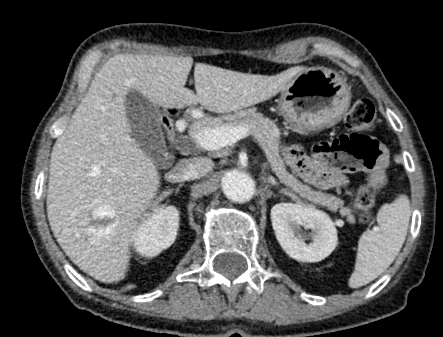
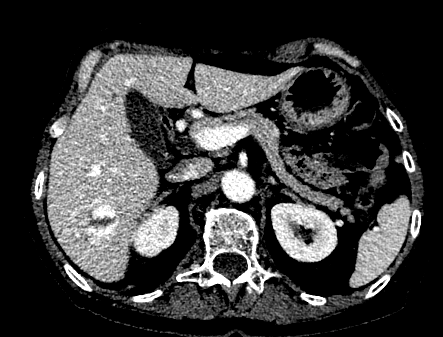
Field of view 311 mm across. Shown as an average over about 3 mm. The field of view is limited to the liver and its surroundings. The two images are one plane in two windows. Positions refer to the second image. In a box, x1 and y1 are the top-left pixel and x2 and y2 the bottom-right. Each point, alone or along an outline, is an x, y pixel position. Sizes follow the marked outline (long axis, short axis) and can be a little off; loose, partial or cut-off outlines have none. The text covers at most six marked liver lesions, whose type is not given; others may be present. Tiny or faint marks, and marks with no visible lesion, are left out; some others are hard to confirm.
CT of the liver with intravenous contrast, portal venous phase, axial slice, soft-tissue window, then liver window.
This slice shows a heterogeneously enhancing lesion in the right hepatic lobe, about 2.9 x 2.3 cm. It ranges from about 60 to 185 HU. Outline: 96,205 110,206 118,216 118,226 114,233 99,243 91,242 87,233 89,210.